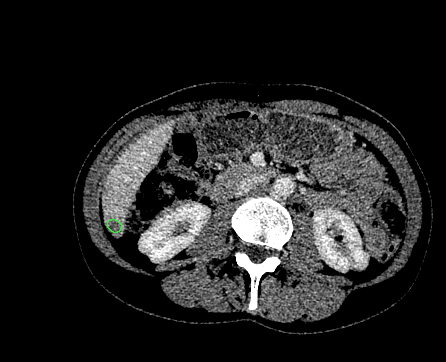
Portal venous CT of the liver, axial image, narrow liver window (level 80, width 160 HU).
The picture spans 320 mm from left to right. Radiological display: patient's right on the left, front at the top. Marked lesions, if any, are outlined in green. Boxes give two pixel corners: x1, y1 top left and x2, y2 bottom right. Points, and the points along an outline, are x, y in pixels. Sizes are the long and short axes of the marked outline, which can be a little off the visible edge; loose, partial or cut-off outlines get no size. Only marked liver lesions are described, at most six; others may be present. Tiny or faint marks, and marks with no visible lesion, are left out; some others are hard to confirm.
Description: There is an oval poorly enhancing, hypoattenuating lesion in the right lobe, toward the back, measuring about 10 x 7 mm. Its attenuation is about 60 HU; the adjacent liver is about 100 HU.
IMPRESSION: Oval poorly enhancing, hypoattenuating lesion in the right lobe, up to 1.0 cm here.